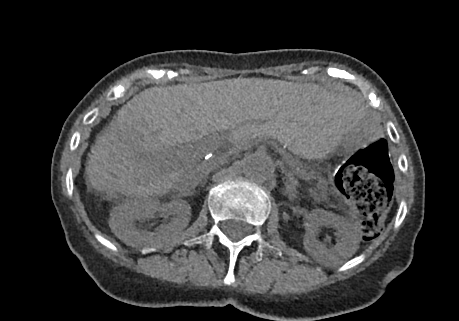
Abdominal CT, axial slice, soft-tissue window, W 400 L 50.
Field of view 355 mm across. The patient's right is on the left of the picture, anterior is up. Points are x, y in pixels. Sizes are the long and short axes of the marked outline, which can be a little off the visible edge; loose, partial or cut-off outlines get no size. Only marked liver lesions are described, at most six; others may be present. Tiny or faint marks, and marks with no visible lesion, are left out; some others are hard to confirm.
FINDINGS: There is a lobulated lesion mainly in the right lobe. Its outline is notched, as when neighboring lesions touch. Location on the image: (151, 163).
Summary: Lobulated lesion mainly in the right lobe on this slice.